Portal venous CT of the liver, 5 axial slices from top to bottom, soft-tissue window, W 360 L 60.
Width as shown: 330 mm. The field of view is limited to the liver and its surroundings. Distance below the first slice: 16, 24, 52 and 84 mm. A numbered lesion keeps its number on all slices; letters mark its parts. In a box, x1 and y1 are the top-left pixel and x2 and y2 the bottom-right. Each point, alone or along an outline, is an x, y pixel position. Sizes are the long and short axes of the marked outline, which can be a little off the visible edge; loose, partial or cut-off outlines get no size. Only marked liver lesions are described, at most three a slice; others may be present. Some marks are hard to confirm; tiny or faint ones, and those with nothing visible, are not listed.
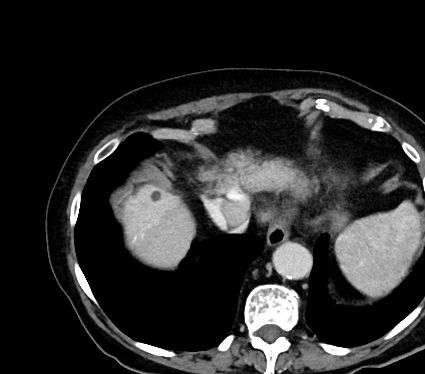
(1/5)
(1) There is a hypoattenuating lesion in the right lobe, measuring about 8 mm. It is too small to characterize. Location on the image: x1=151 y1=191 x2=160 y2=200.
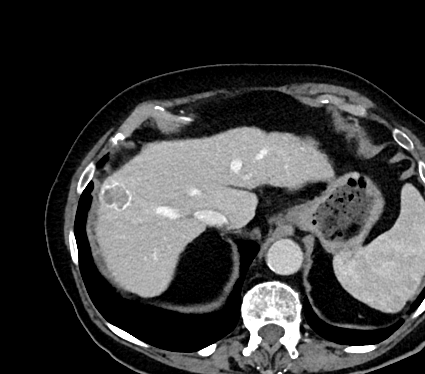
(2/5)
(2) Hypoattenuating focal lesion in the right liver lobe, about 20 x 15 mm. Its attenuation is about 95 HU; the adjacent liver is about 130 HU. Its bounding box is x1=103 y1=187 x2=127 y2=207.
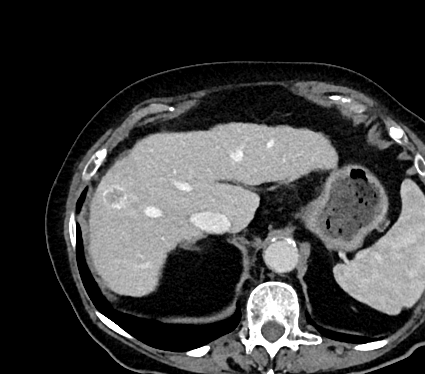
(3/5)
(2) This slice shows a hypoattenuating lesion in the right liver lobe. It is hypoattenuating to the liver parenchyma by about 30 HU (100 versus 130 HU). It lies at (115, 196).
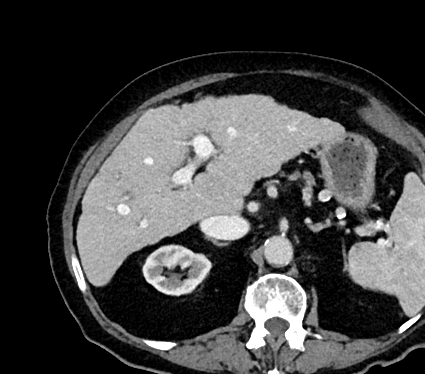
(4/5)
No marked lesion here. Liver attenuation is about 125 HU.
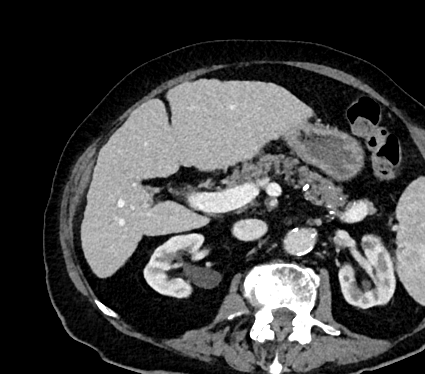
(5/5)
No liver lesion is outlined on this slice. Liver attenuation is about 125 HU.
Impression: These slices show two marked liver lesions in the right lobe.